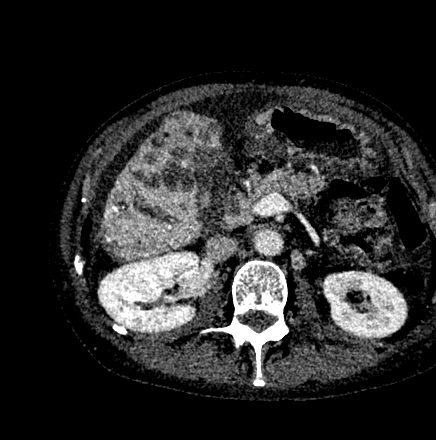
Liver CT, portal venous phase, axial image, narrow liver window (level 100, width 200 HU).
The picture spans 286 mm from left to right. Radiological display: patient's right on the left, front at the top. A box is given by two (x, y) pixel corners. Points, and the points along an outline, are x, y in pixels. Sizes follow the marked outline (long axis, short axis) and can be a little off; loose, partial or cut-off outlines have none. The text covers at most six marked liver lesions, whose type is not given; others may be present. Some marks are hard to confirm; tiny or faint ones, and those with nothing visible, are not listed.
- Findings: This slice shows a large hypoattenuating mass lesion in the liver. It is larger on the slices above.
- Appearance: Its attenuation is about 70 HU; the adjacent liver is about 110 HU. It is partially enhancing, ranging from about 35 to 110 HU. It could be a cluster of lesions or two adjacent lesions that have merged.
- Position: (191, 157).
- Impression: Large hypoattenuating mass lesion in the liver on this slice.